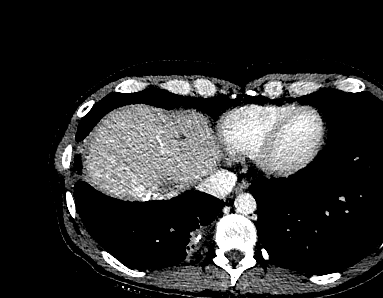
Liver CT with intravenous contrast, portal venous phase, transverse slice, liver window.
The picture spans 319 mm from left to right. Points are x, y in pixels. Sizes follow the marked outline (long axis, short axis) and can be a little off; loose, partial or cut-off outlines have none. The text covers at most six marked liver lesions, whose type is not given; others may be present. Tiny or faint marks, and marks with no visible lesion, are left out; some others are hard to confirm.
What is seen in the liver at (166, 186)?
Hypoattenuating lesion in the right liver lobe, posteriorly. Its attenuation is about 60 HU; the adjacent liver is about 90 HU.
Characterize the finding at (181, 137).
Hypoattenuating lesion in the liver. This slice passes near its upper end.